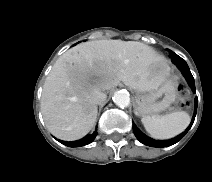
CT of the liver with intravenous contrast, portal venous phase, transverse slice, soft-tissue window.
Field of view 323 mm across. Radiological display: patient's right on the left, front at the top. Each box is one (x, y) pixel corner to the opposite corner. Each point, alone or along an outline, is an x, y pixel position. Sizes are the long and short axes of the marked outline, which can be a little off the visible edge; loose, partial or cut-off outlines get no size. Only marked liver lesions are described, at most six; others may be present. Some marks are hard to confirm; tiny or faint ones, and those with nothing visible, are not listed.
Description: At least three marked liver lesions are seen on this slice. (1) Large hypoattenuating lesion, in the liver, at (85, 77). (2) 3.6 x 2.3 cm ovoid hypoattenuating lesion in the left liver lobe, within (147, 61) to (166, 79). (3) 0.9 cm hypoattenuating lesion in the left liver lobe, within (134, 76) to (138, 80). Lesion 1 measures about 90 HU against about 115 HU in the liver around it. It could be a cluster of lesions or two adjacent lesions that have merged.
Impression: Multiple liver lesions in both lobes. All are hypoattenuating to the liver.